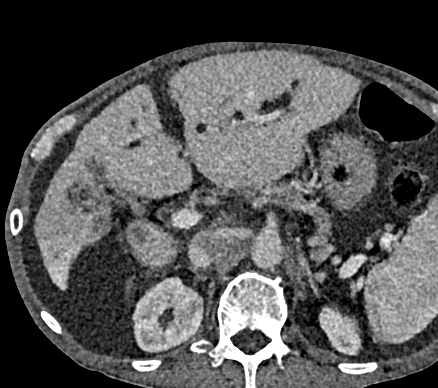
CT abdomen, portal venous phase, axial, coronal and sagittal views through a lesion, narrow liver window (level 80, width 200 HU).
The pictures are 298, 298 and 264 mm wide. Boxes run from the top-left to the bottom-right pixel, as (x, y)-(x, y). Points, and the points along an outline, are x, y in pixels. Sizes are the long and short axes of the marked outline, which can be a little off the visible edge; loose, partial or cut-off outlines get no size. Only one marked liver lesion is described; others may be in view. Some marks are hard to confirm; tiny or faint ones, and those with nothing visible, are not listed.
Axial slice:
There is an ovoid hypoattenuating, poorly enhancing lesion in the right hepatic lobe, measuring about 15 by 10 mm. Its attenuation is about 55 HU; the adjacent liver is about 95 HU. It lies within (85, 158)-(105, 176).
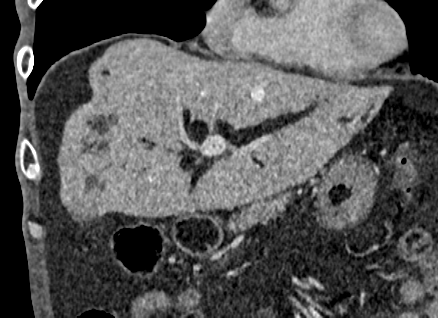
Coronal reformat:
14 by 11 mm. Position: (85, 175)-(104, 189).
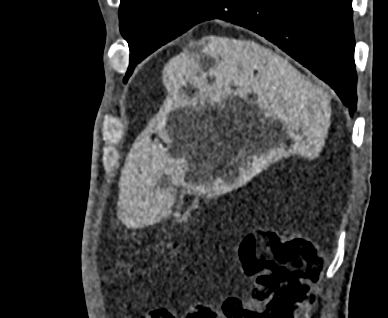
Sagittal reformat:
12 by 10 mm. Position: (158, 175)-(174, 189).
IMPRESSION: The lesion spans 14 mm transverse, 13 mm anteroposterior and 10 mm craniocaudal, volume about 0.83 mL.